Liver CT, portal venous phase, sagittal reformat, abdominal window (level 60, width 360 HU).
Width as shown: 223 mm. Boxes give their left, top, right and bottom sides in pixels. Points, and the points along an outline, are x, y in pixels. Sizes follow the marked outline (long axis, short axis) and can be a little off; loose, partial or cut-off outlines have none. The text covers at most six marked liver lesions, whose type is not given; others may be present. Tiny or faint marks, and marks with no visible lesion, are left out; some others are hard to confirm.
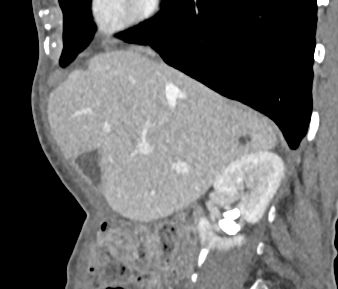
- Findings: There is a hypoattenuating focal lesion in the right hepatic lobe, posteriorly, measuring about 9 mm. It is too small to characterize.
- Position: (242, 135) (247, 135) (250, 138) (249, 143) (245, 146) (240, 144) (238, 140) (239, 136).
- Impression: Hypoattenuating focal lesion, 9 mm, in the right hepatic lobe.